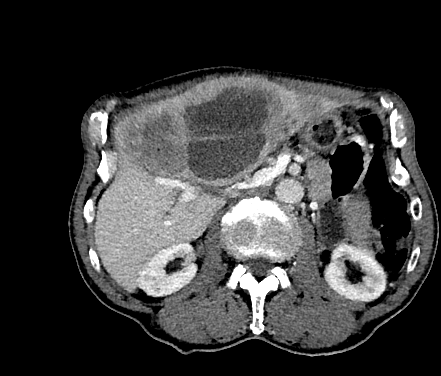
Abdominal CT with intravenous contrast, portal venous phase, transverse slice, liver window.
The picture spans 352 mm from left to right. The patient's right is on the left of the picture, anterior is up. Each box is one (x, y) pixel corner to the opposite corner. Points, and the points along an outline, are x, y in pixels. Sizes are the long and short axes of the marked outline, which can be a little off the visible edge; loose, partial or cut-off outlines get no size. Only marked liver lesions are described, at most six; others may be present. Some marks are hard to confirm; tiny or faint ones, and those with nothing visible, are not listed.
On this image: There is a poorly enhancing, hypoattenuating lesion in the liver, measuring about 127 x 65 mm. It is hypoattenuating to the liver parenchyma by about 40 HU (40 versus 80 HU). Its outline runs through 233,86 262,89 275,102 263,127 264,143 252,164 229,178 204,180 188,169 174,175 152,176 129,160 123,140 124,127 129,121 140,122 149,116 167,112 180,122 187,106 211,100 224,89.
IMPRESSION: Poorly enhancing, hypoattenuating lesion in the liver, up to 12.7 cm here.